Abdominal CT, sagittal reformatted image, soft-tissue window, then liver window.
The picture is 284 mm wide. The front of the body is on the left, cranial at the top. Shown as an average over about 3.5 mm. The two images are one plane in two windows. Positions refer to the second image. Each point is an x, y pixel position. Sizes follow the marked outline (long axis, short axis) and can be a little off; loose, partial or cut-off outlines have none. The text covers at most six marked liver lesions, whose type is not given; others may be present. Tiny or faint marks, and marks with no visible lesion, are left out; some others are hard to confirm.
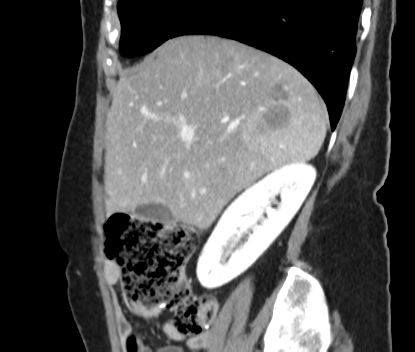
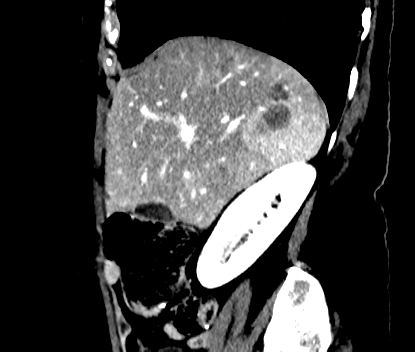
{"findings": "Hypoattenuating lesion in the right liver lobe, toward the back, about 35 x 20 mm overall.", "appearance": "It is hypoattenuating to the liver parenchyma by about 40 HU (65 versus 105 HU). It may consist of adjoining lesions.", "impression": "Hypoattenuating lesion in the right liver lobe, up to 3.5 cm here."}